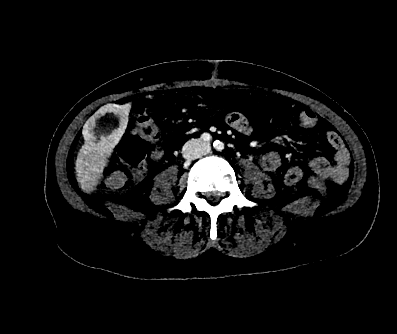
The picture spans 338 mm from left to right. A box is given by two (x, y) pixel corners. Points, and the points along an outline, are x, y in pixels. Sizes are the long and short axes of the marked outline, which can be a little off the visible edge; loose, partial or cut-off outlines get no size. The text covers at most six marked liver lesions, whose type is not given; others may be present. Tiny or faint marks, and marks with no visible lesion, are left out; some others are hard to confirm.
Liver CT with intravenous contrast, portal venous phase, transverse slice, liver window.
FINDINGS: Hypoattenuating lesion in the right liver lobe, anteriorly, subcapsular. It is hypoattenuating to the liver parenchyma by about 30 HU (75 versus 105 HU). It enhances only in part, measuring from about 10 to 125 HU. Location on the image: (108, 125).
IMPRESSION: Hypoattenuating lesion in the right liver lobe.